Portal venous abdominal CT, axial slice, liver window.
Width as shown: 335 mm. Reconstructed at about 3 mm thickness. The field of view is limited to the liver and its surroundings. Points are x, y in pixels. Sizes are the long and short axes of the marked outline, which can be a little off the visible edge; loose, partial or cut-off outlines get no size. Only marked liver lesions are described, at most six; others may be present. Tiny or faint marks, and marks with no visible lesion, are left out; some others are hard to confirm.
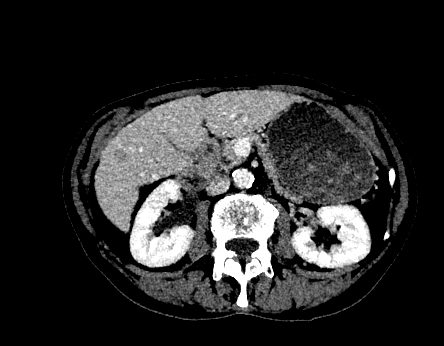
On this image: This slice shows an oval slightly hypoattenuating lesion in the right hepatic lobe, about 12 x 9 mm. Its attenuation is about 95 HU; the adjacent liver is about 110 HU. It lies at (119, 154).
IMPRESSION: Oval slightly hypoattenuating lesion in the right hepatic lobe, up to 1.2 cm here.